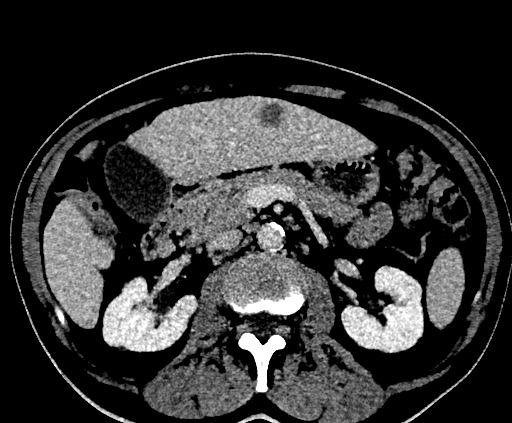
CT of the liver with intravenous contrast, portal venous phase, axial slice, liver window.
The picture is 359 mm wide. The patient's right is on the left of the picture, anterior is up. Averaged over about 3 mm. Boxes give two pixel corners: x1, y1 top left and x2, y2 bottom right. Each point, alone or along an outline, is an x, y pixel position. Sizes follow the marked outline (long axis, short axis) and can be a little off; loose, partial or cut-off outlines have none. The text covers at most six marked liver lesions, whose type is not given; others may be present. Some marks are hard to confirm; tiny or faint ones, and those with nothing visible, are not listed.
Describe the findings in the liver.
There is a rounded poorly enhancing, hypoattenuating focal lesion in the left lobe, measuring about 2.0 x 1.9 cm.
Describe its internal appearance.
Its attenuation is about 55 HU; the adjacent liver is about 100 HU.
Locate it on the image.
Outline: 269,102 279,103 284,110 284,120 279,126 264,126 260,122 258,116 259,111 263,105.